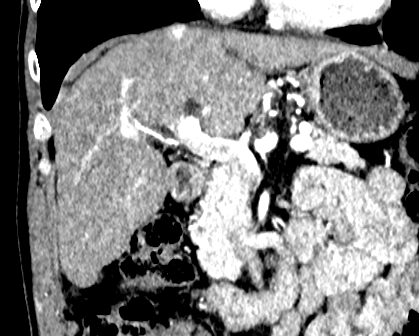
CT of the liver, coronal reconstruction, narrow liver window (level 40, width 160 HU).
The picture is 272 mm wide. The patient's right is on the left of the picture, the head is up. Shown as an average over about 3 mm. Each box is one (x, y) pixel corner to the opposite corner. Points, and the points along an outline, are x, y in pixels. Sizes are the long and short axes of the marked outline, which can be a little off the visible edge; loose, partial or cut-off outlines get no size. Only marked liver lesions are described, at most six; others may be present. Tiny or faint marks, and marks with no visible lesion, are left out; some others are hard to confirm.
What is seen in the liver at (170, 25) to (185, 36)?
Oval hyperattenuating lesion in the liver, about 11 by 8 mm. It measures about 125 HU against about 60 HU in the liver around it.
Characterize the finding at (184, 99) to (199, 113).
Round hypoattenuating focal lesion in the liver, about 10 by 10 mm. It is hypoattenuating to the liver parenchyma by about 60 HU (5 versus 65 HU). It is well defined.